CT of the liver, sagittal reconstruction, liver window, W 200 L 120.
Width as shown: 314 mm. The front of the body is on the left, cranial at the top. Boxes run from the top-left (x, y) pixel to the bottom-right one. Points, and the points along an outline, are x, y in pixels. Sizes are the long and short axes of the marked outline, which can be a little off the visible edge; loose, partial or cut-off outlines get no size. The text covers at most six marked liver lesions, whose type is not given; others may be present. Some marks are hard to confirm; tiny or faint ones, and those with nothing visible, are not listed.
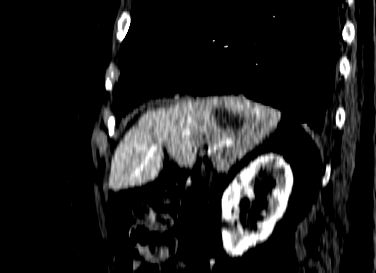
FINDINGS: This plane shows a hypoattenuating lesion in the liver, about 28 by 18 mm. It measures about 50 HU against about 130 HU in the liver around it. Its outline runs through 218,105 224,105 225,108 229,108 230,111 234,111 235,114 239,114 239,116 242,117 241,128 238,128 237,131 229,131 228,128 219,128 216,117 214,116 213,113 214,108 217,108.
Conclusion: Hypoattenuating lesion in the liver, up to 2.8 cm here.